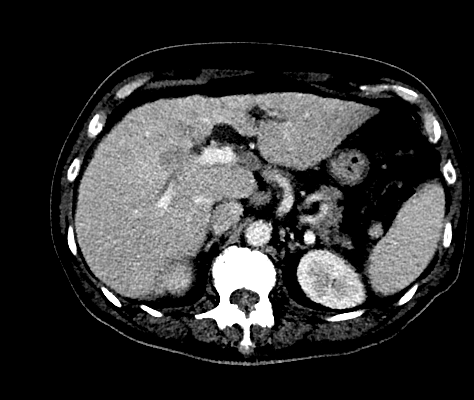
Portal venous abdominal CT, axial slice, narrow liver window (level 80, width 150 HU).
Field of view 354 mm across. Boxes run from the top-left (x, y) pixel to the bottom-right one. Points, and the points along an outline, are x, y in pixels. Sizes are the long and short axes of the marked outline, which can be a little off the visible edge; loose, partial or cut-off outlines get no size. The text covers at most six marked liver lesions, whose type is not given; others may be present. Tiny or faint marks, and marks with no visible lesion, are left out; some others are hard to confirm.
On this image: There is a round mildly hypoattenuating focal lesion in the liver, measuring about 2.3 x 2.0 cm. It is hypoattenuating to the liver parenchyma by about 15 HU (85 versus 100 HU). Its outline runs through 171,146 178,146 182,148 189,157 189,162 179,172 174,172 165,168 160,162 161,153.
Summary: Round mildly hypoattenuating focal lesion in the liver, 2.3 cm on this slice.